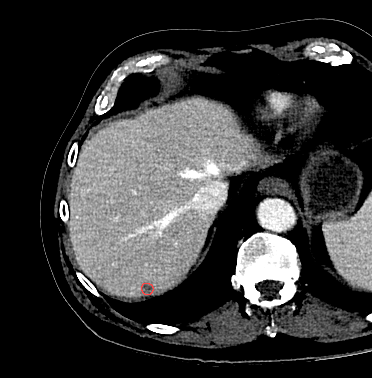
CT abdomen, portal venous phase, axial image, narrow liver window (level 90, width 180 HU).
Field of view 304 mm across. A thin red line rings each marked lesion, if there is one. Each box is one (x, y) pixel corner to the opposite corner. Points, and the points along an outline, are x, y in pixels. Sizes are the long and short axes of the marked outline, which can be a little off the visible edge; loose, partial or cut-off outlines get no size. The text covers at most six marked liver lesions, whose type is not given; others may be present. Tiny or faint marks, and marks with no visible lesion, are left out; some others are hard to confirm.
This slice shows a hypoattenuating lesion in the right hepatic lobe, toward the back, about 9 mm. At this size it is too small to characterize.